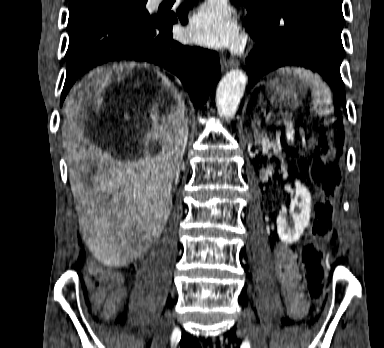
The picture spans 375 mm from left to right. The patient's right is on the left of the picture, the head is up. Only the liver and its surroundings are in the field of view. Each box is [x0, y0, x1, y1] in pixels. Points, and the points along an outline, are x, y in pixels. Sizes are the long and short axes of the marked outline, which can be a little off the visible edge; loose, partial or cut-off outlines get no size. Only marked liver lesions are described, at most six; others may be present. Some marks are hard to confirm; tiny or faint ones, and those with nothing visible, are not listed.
CT of the upper abdomen with intravenous contrast, portal venous phase, coronal reconstruction, liver window, W 180 L 90.
- Findings: At least two marked liver lesions are seen on this plane. (1) Large hypoattenuating mass lesion in the right lobe, at (127, 112). (2) Faintly hypoattenuating lesion in the right lobe, at (87, 172).
- Appearance: Lesion 1 is hypoattenuating to the liver parenchyma by about 55 HU (35 versus 90 HU). It is partially enhancing, ranging from about 10 to 90 HU.
- Impression: Multiple liver lesions in the right lobe.